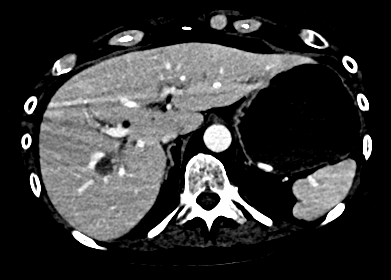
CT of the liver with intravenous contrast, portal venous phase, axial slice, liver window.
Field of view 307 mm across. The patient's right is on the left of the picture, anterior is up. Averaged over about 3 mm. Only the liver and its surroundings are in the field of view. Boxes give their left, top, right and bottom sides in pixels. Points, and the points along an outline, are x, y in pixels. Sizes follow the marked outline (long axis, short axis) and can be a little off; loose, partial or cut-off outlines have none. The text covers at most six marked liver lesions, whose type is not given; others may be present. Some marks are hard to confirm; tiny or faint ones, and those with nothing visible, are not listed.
Description: There is a poorly enhancing, hypoattenuating lesion in the right hepatic lobe, measuring about 16 by 14 mm. Its attenuation is about 60 HU; the adjacent liver is about 120 HU. It is well defined. Its outline runs through (107, 156) (110, 157) (114, 163) (113, 169) (109, 173) (100, 174) (96, 171) (95, 165) (101, 158).
IMPRESSION: Poorly enhancing, hypoattenuating lesion, 1.6 cm, in the right hepatic lobe.